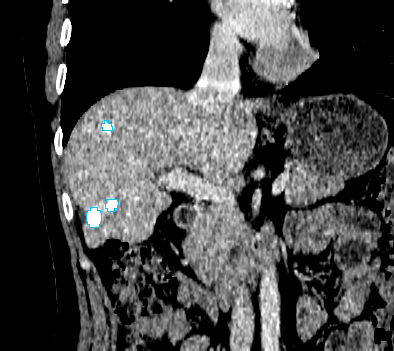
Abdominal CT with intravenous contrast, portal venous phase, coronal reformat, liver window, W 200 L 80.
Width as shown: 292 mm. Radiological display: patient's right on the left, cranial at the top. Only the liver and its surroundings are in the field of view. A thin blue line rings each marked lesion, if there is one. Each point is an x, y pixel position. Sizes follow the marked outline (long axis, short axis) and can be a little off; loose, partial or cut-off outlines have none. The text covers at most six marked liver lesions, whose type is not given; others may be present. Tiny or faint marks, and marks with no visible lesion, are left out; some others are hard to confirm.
Three focal liver lesions are marked on this plane. (1) 14 x 11 mm oval markedly hyperattenuating lesion in the right hepatic lobe, at (93, 217). (2) Rounded markedly hyperattenuating lesion, 10 x 8 mm, in the right liver lobe, at (110, 204). (3) Markedly hyperattenuating lesion, 8 mm, in the right hepatic lobe, at (106, 126). Lesion 1 contains markedly hyperattenuating material (over 300 HU).